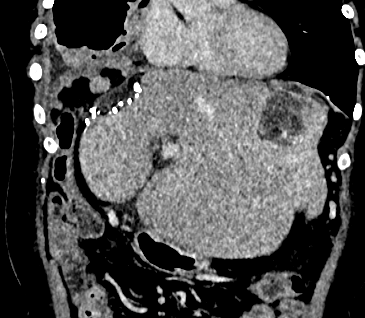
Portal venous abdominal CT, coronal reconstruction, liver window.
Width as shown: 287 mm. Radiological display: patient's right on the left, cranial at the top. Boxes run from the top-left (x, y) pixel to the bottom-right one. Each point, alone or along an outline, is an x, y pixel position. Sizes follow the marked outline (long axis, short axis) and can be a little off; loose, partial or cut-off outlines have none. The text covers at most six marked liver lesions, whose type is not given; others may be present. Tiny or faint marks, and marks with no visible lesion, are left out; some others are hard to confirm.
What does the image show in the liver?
This plane shows a hypoattenuating, poorly enhancing mass lesion in the liver, about 49 x 37 mm.
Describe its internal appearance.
It is hypoattenuating to the liver parenchyma by about 40 HU (45 versus 85 HU).
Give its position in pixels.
Location on the image: (258, 87) to (312, 144).